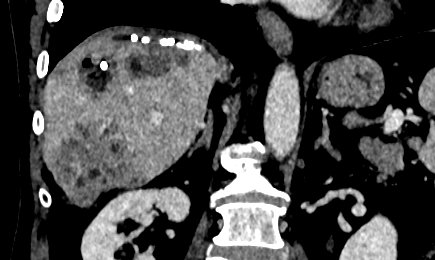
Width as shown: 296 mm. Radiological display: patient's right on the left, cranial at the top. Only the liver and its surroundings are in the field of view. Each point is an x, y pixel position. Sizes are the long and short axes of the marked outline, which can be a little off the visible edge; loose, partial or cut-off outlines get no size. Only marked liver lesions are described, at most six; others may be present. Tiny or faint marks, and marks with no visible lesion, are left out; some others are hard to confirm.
Portal venous CT of the liver, coronal reformatted image, liver window, W 200 L 100.
FINDINGS: This plane shows three marked areas, which belong to two liver lesions. (1) Lobulated hypoattenuating mass lesion in the right lobe, subcapsular, 66 x 53 mm overall, at (88, 163). (2a) Lobulated hypoattenuating part, in the right lobe, subcapsular, at (152, 59). (2b) Hypoattenuating part, 25 x 20 mm, in the right liver lobe, at (96, 78). Lesion 1 is hypoattenuating to the liver parenchyma by about 30 HU (80 versus 110 HU). Its outline is notched, as when neighboring lesions touch.
IMPRESSION: Multiple liver lesions in the right lobe. All are hypoattenuating to the liver.